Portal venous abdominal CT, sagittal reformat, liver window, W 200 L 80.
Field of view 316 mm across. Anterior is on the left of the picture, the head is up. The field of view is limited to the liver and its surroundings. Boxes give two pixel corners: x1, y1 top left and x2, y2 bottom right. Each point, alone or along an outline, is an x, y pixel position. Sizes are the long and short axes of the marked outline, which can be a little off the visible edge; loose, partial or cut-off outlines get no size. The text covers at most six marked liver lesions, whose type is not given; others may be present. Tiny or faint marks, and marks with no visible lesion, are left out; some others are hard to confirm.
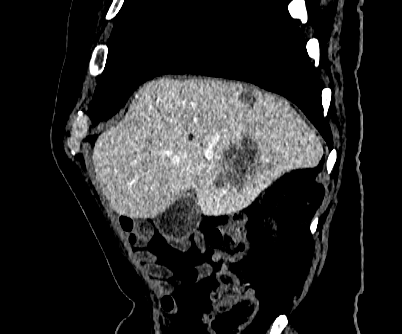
Three marked liver lesions are seen on this plane. (1) Hypoattenuating, poorly enhancing lesion, 49 x 35 mm, in the right liver lobe, within x1=214 y1=136 x2=264 y2=190. (2) Oval hypoattenuating, poorly enhancing lesion in the right hepatic lobe, at (247, 95). Only its margin lies in this plane. (3) Hypoattenuating lesion, 5 mm, in the right liver lobe, within x1=188 y1=134 x2=193 y2=139. At this size, lesion 3 is too small to characterize. Lesion 1 measures about 55 HU against about 110 HU in the liver around it.